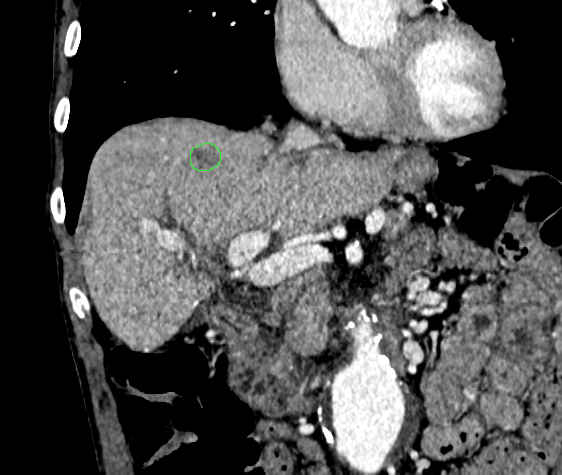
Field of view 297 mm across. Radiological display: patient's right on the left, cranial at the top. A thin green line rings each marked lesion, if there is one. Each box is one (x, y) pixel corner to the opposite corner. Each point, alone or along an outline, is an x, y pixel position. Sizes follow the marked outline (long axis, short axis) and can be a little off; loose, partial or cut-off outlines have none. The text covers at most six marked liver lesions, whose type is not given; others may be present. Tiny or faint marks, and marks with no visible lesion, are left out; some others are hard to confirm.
CT of the upper abdomen with intravenous contrast, portal venous phase, coronal reconstruction, narrow liver window (level 80, width 200 HU).
- Findings: A round hypoattenuating lesion is seen in the liver; it measures about 16 x 13 mm on this plane.
- Appearance: Its attenuation is about 70 HU; the adjacent liver is about 95 HU.
- Impression: Round hypoattenuating lesion in the liver, up to 1.6 cm here.